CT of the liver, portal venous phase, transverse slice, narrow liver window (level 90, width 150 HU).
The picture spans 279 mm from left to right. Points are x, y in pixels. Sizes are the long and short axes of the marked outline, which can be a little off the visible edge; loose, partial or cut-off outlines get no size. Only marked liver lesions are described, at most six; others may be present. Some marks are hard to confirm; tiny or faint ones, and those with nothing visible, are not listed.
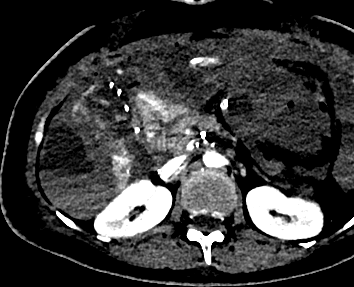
On this image: There is a large lesion in the right liver lobe, subcapsular. It is partially enhancing, ranging from about 20 to 85 HU. Location on the image: (83, 176).
Impression: Large lesion in the right liver lobe.